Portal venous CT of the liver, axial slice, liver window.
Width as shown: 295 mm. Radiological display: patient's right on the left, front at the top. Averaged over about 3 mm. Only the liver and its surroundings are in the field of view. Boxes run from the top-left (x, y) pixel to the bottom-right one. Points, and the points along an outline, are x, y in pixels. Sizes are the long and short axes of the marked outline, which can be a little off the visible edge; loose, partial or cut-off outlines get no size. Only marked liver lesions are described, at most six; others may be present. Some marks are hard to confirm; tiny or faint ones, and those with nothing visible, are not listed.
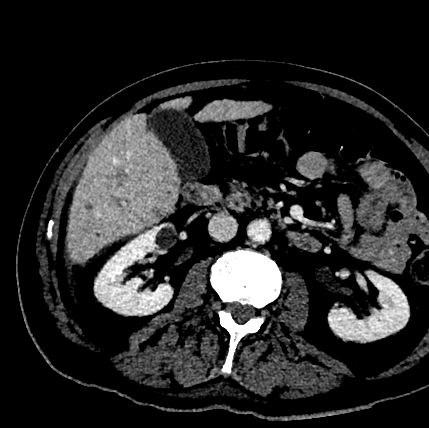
Findings: Two focal liver lesions are marked on this slice. (1) Hypoattenuating focal lesion in the right hepatic lobe, at (159, 213). It is larger on the slices above. (2) 5 mm hypoattenuating focal lesion in the right hepatic lobe, within (85, 203) to (91, 209). Lesion 2 is too small to characterize.
Summary: Multiple liver lesions in the right lobe.